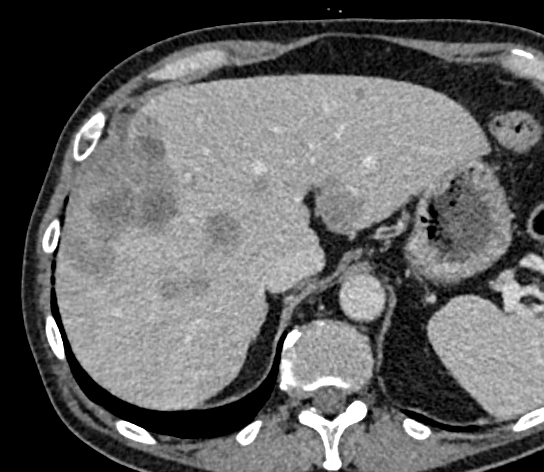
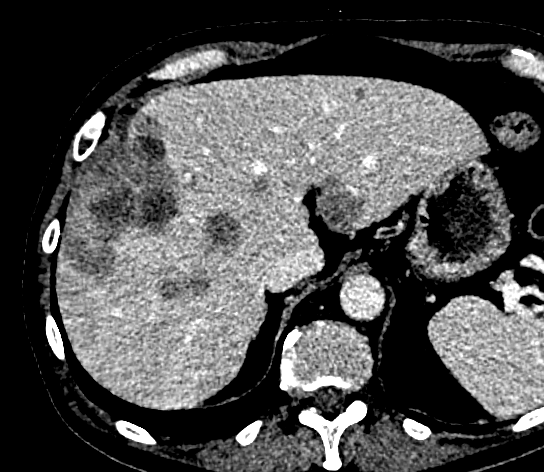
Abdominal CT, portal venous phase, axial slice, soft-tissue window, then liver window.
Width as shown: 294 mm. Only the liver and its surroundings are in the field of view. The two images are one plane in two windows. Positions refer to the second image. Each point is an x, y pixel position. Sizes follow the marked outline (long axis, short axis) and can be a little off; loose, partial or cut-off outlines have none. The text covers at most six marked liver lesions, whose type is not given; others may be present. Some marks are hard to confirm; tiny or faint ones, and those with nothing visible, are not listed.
Description: There are six marked areas on this slice; they are parts of five liver lesions. (1) Hypoattenuating mass in the right liver lobe, 9.3 x 5.7 cm overall, at (128, 183). (2) 2.6 x 2.4 cm rounded hypoattenuating focal lesion mainly in the left lobe, at (340, 209). (3a) Round hypoattenuating, poorly enhancing part, in the liver, at (222, 231). This slice passes near its lower end. (3b) Hypoattenuating part in the right hepatic lobe, at (171, 288). It is larger on the slices above. (4) Hypoattenuating lesion, 1.0 x 0.8 cm, in the liver, at (260, 185). (5) 0.5 cm hypoattenuating lesion in the left liver lobe, at (359, 93). At this size, lesion 5 is too small to characterize. Lesion 1's attenuation is about 60 HU; the adjacent liver is about 100 HU. It enhances only in part, measuring from about 30 to 85 HU. Its outline is notched, as when neighboring lesions touch.
Conclusion: Multiple liver lesions in both lobes, up to 9.3 cm here. All are hypoattenuating to the liver.